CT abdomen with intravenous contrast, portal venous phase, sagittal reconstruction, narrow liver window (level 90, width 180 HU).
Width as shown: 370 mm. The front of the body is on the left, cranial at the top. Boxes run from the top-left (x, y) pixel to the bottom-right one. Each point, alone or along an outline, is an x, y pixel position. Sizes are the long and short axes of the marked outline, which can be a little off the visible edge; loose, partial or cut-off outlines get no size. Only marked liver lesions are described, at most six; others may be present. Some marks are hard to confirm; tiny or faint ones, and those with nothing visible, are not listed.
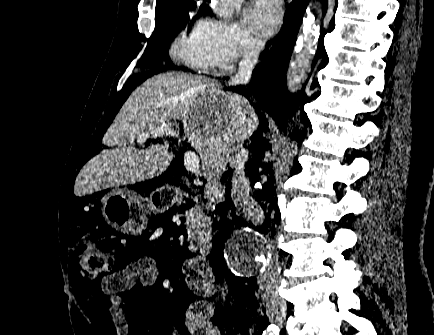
{"findings": "This plane shows a rounded hypoattenuating mass lesion in the left lobe, about 4.2 x 3.6 cm.", "appearance": "It is hypoattenuating to the liver parenchyma by about 30 HU (75 versus 105 HU).", "position": "Its edge follows 200,93 217,93 224,95 229,103 229,118 224,120 225,127 223,132 218,135 211,136 210,138 202,138 201,136 191,131 191,129 187,125 188,110 197,95.", "impression": "Rounded hypoattenuating mass lesion, 4.2 cm, in the left lobe."}